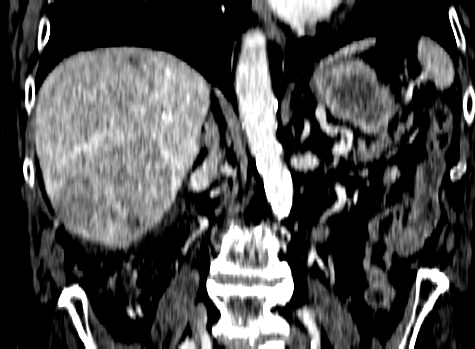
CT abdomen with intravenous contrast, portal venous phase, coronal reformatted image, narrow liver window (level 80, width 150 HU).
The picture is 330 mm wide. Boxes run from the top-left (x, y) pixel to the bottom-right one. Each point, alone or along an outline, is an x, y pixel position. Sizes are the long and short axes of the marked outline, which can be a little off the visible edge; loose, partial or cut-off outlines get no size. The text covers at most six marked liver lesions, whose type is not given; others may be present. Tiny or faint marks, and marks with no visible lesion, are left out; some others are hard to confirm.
On this image: Two marked liver lesions are seen on this plane. (1) Large hypoattenuating lesion, in the right liver lobe, at (119, 194). (2) Poorly enhancing, hypoattenuating lesion, 1.1 x 0.9 cm, in the right lobe, outline 130,54 137,54 137,57 141,58 141,64 139,67 131,67 131,65 128,64 127,58 130,57. Lesion 1's attenuation is about 90 HU; the adjacent liver is about 110 HU.
Summary: Multiple liver lesions in the right lobe.